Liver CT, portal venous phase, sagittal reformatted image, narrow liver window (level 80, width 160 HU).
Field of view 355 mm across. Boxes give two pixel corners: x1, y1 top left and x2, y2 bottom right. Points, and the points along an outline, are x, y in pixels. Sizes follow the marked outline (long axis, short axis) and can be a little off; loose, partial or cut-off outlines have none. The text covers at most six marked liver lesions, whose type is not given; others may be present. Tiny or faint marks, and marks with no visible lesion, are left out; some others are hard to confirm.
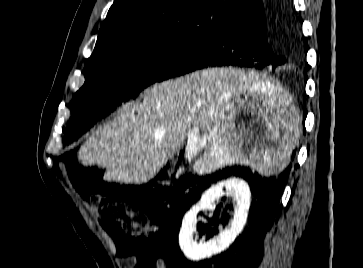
Description: Large hypoattenuating lesion in the right liver lobe. Its attenuation is about 80 HU; the adjacent liver is about 105 HU. It shows heterogeneous contrast enhancement, from about 40 to 105 HU. It lies at (251, 128).
IMPRESSION: Large hypoattenuating lesion in the right liver lobe.